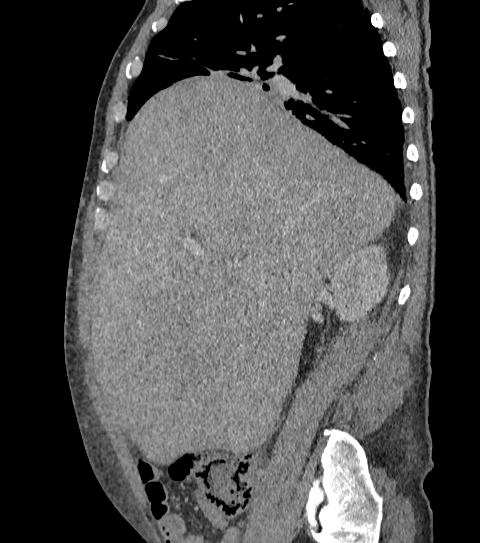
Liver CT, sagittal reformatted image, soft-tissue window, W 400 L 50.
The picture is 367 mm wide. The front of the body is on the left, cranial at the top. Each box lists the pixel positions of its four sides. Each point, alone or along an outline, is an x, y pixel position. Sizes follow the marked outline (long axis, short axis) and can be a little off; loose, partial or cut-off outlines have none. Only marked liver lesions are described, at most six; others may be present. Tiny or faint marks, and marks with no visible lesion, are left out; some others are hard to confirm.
- Findings: This plane shows a large lobulated heterogeneous lesion in the liver.
- Appearance: It could be a cluster of lesions or two adjacent lesions that have merged.
- Position: (174, 320).
- Impression: Large lobulated heterogeneous lesion in the liver on this plane.